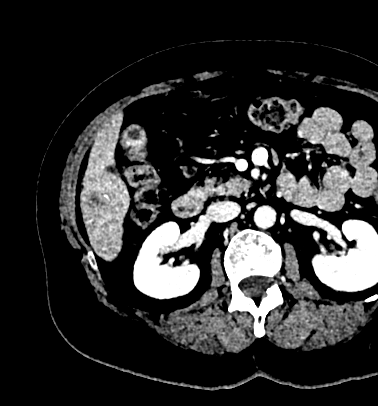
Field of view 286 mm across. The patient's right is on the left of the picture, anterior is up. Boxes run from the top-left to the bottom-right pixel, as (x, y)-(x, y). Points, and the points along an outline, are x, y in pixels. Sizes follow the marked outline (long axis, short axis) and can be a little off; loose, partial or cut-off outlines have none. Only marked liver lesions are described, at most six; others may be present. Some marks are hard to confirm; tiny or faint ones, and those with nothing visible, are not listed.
Portal venous liver CT, axial slice, liver window, W 180 L 70.
FINDINGS: A hypoattenuating lesion is seen in the right liver lobe. It is larger on the slices below. Position: (94, 200).
IMPRESSION: Hypoattenuating lesion in the right liver lobe.